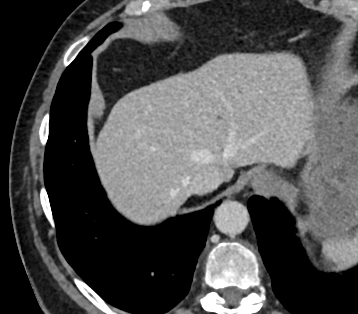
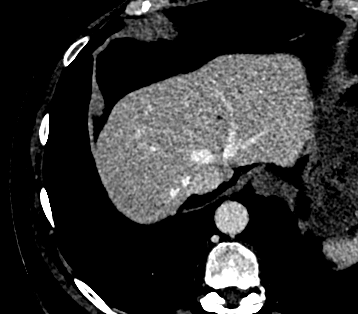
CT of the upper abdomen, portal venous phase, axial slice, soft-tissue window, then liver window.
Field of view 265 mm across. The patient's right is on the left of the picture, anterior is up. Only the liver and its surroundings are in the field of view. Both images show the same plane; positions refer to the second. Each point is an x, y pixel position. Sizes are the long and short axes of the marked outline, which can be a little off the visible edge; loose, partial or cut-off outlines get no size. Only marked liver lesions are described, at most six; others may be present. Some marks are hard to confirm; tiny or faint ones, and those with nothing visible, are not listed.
There is a hypoattenuating lesion in the left hepatic lobe, measuring about 4 mm. It is too small to characterize. Position: (218, 117).